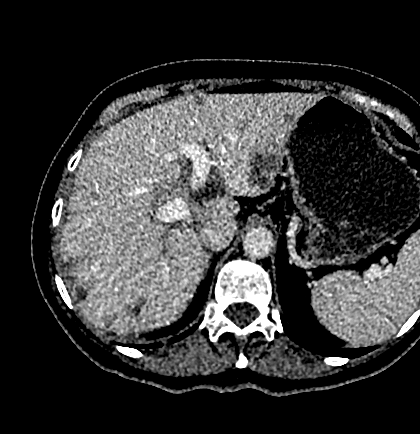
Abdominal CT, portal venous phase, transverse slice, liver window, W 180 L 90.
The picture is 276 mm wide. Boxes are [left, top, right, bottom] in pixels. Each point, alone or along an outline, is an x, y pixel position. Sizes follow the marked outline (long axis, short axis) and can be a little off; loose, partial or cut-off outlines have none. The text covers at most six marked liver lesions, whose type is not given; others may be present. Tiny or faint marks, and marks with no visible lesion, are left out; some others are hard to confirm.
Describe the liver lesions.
This slice shows at least five marked liver lesions. (1) Rounded hypoattenuating focal lesion, 2.6 x 2.2 cm, mainly in the left lobe, subcapsular, outline 256,151 272,153 280,161 280,167 273,183 265,189 252,186 248,181 248,173 250,169 249,161 251,155. (2) 1.2 x 0.8 cm ovoid hypoattenuating, poorly enhancing focal lesion in the right liver lobe, posteriorly, outline 140,298 144,299 145,303 141,312 135,315 132,313 130,308. (3) Hypoattenuating lesion, 0.9 cm, in the right liver lobe, posteriorly, outline 77,288 85,290 86,294 84,298 79,299 75,296 74,291. (4) Hypoattenuating lesion, 0.6 x 0.4 cm, in the right lobe, outline 69,261 71,261 72,266 70,268 66,268 66,264. (5) Hypoattenuating focal lesion, 0.5 cm, in the left liver lobe, outline 197,97 202,99 202,103 198,103 196,101. At this size, lesions 3, 4 and 5 are too small to characterize.
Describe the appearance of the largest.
Lesion 1's attenuation is about 55 HU; the adjacent liver is about 105 HU. It is partially enhancing, ranging from about 25 to 90 HU.